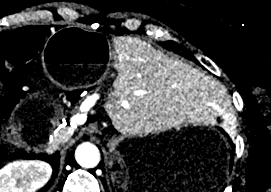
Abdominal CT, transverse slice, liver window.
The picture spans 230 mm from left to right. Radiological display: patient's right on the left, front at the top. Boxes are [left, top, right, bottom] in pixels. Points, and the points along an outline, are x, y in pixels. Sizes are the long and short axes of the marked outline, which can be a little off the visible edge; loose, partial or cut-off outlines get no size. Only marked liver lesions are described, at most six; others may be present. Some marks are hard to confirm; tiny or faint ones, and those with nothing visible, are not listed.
A hypoattenuating lesion is seen in the liver; it measures about 6 mm on this slice. Location on the image: [217, 118, 222, 123].